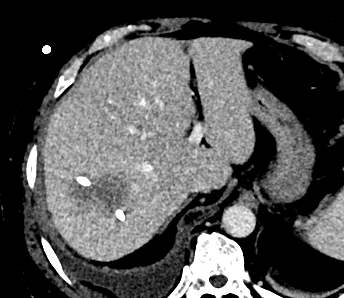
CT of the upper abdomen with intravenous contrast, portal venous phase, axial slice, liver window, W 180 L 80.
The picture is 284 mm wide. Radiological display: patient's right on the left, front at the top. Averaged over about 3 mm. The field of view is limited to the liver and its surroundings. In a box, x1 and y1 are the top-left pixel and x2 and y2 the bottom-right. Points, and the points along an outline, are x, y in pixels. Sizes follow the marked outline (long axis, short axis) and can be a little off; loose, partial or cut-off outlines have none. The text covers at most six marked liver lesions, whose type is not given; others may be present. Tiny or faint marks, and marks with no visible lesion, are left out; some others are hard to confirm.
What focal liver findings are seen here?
There is a hypoattenuating lesion in the right liver lobe. This slice passes near its lower end.
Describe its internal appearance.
It measures about 70 HU against about 105 HU in the liver around it. A markedly hyperattenuating focus of over 1000 HU lies within it at (86, 182).
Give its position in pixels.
It lies at (103, 194).